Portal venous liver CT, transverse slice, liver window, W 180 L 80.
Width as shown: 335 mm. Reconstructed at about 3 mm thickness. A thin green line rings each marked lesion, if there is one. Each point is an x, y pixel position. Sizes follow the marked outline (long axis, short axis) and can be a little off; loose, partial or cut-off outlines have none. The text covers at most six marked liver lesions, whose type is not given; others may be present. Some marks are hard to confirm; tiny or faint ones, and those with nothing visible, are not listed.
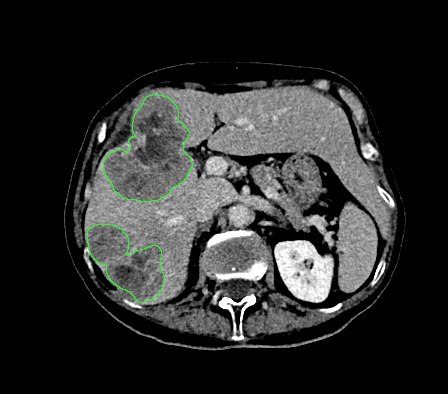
On this image: This slice shows two marked liver lesions. (1) 8.1 x 5.7 cm hypoattenuating lesion in the liver, at (156, 163). (2) Lobulated hypoattenuating mass, 7.0 x 4.1 cm overall, in the right lobe, at (140, 273). Lesion 1 measures about 65 HU against about 90 HU in the liver around it.
Conclusion: Two liver lesions, the largest 8.1 cm on this slice.